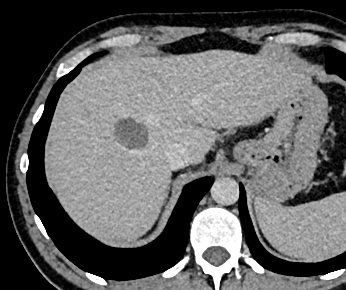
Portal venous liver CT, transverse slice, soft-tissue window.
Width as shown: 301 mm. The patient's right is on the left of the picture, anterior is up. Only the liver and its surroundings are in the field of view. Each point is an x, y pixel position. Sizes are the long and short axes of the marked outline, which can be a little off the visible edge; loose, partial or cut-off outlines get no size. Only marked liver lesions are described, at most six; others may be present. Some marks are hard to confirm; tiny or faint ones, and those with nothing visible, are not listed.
There is an ovoid hypoattenuating lesion mostly in the right hepatic lobe, measuring about 32 by 24 mm. Its attenuation is about 35 HU; the adjacent liver is about 105 HU. Its margin is well defined.